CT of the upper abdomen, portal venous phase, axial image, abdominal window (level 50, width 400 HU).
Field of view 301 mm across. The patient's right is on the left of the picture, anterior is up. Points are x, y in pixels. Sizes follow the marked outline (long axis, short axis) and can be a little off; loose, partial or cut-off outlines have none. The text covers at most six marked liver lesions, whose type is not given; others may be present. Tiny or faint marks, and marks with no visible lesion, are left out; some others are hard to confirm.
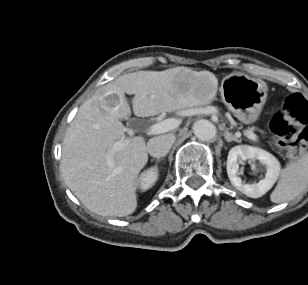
This slice shows a hypoattenuating lesion mostly in the left hepatic lobe, about 42 by 29 mm. Its attenuation is about 90 HU; the adjacent liver is about 110 HU.